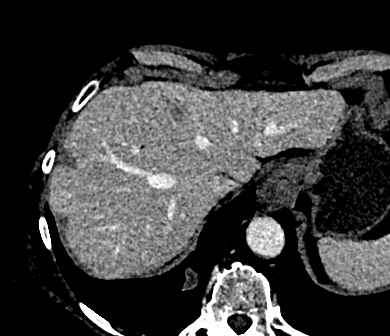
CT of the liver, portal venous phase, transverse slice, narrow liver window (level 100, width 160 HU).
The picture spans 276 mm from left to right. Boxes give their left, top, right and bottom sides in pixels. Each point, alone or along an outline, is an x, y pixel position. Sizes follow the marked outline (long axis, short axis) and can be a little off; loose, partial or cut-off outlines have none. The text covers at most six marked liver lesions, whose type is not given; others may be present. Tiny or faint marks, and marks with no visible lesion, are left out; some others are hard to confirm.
Hypoattenuating lesion in the liver, about 12 by 10 mm. It measures about 75 HU against about 110 HU in the liver around it. Location on the image: left=171, top=104, right=184, bottom=120.